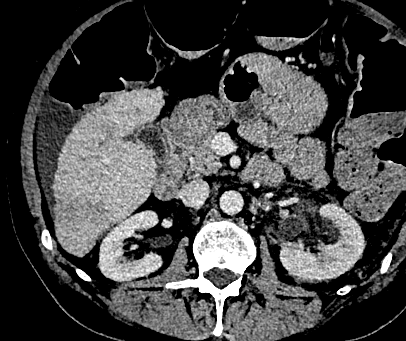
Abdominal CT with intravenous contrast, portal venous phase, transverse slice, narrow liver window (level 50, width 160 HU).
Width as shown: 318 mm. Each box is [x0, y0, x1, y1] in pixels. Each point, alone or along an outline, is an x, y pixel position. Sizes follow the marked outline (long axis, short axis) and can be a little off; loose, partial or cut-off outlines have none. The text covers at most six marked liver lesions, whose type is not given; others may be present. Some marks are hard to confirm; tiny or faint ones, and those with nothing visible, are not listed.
FINDINGS: A mildly hypoattenuating mass lesion is seen in the right liver lobe. It is hypoattenuating to the liver parenchyma by about 10 HU (60 versus 70 HU). It lies at (72, 212).
Summary: Mildly hypoattenuating mass lesion in the right liver lobe.